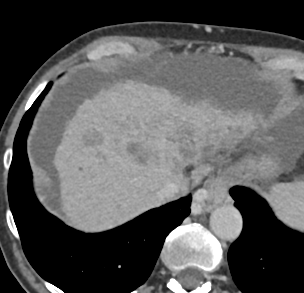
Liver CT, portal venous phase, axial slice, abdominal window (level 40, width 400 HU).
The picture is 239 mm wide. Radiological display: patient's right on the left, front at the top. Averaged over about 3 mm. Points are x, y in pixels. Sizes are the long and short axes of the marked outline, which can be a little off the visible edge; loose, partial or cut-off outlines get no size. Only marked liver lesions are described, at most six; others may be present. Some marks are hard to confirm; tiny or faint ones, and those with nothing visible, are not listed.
FINDINGS: Three marked liver lesions are seen on this slice. (1) Hypoattenuating lesion mainly in the left lobe, at (184, 137). (2) 18 by 14 mm hypoattenuating lesion in the right liver lobe, at (92, 138). (3) Hypoattenuating lesion, in the liver, at (135, 149). It is larger on the slices above. Lesion 1 measures about 65 HU against about 90 HU in the liver around it.
Impression: Three liver lesions in both lobes on this slice. All are hypoattenuating to the liver.